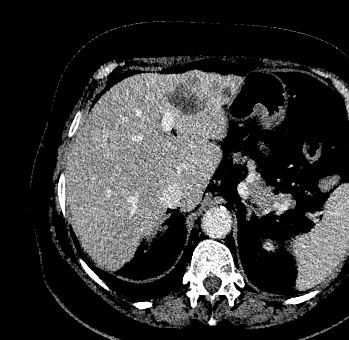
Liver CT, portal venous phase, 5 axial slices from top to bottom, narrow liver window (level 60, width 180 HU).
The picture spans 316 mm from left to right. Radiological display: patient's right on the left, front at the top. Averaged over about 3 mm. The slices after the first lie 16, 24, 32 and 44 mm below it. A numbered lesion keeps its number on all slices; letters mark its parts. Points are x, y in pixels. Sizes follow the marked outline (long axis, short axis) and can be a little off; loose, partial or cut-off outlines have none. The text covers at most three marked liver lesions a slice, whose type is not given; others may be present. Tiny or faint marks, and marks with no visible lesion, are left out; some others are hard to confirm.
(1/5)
Two focal liver lesions are marked on this slice. (1) Lobulated poorly enhancing, hypoattenuating mass lesion in the left hepatic lobe, at (183, 98). (2) 1.0 x 0.9 cm rounded hypoattenuating lesion in the left lobe, at (226, 92). Lesion 1 is hypoattenuating to the liver parenchyma by about 45 HU (35 versus 80 HU). It may consist of adjoining lesions.
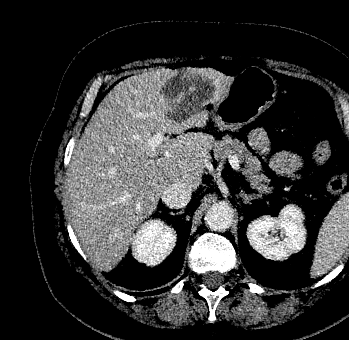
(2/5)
(1) There is a hypoattenuating lesion in the left lobe, measuring about 5.2 x 4.2 cm. It is hypoattenuating to the liver parenchyma by about 45 HU (30 versus 75 HU).
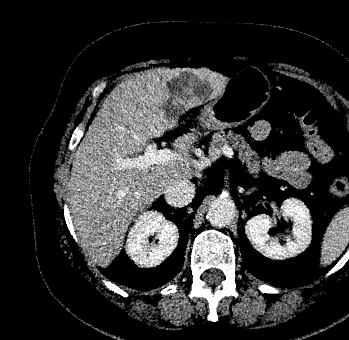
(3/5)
(1) A poorly enhancing, hypoattenuating lesion is seen in the left lobe, subcapsular. It is hypoattenuating to the liver parenchyma by about 35 HU (40 versus 75 HU). Position: (185, 90).
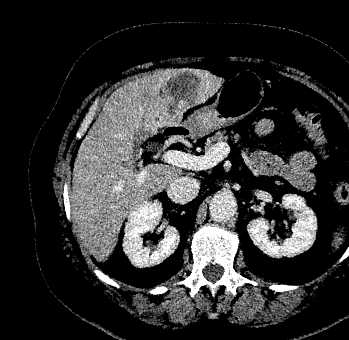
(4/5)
This slice shows two marked liver lesions. (1) 4.3 x 3.2 cm hypoattenuating, poorly enhancing mass lesion in the left liver lobe, at (183, 90). (3) Hypoattenuating lesion in the liver, at (141, 132). This slice passes near its upper end. Lesion 1 is hypoattenuating to the liver parenchyma by about 40 HU (40 versus 80 HU).
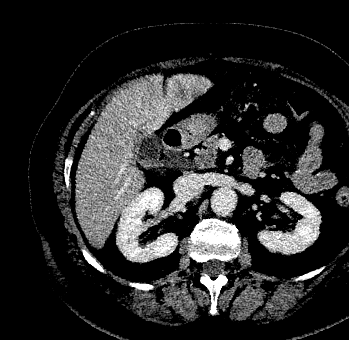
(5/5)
Two focal liver lesions are marked on this slice. (1) Hypoattenuating focal lesion in the left lobe, at (181, 90). This slice passes near its lower end. (3) Hypoattenuating focal lesion in the liver, at (139, 134). Lesion 1 is hypoattenuating to the liver parenchyma by about 25 HU (50 versus 75 HU).
Summary: These slices show three marked liver lesions.